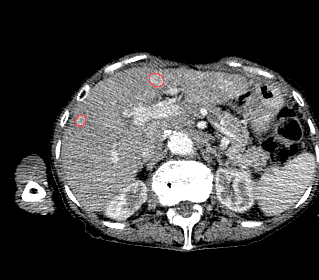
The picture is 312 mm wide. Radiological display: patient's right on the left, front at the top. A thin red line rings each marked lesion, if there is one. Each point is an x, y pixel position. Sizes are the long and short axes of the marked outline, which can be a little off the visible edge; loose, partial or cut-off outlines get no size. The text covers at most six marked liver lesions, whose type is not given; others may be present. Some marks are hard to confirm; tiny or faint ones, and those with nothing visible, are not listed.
CT abdomen, axial slice, liver window.
Two marked liver lesions are seen on this slice. (1) Hyperattenuating lesion, 14 x 11 mm, in the liver, at (155, 79). (2) Hyperattenuating lesion, 10 x 8 mm, in the right lobe, at (80, 121). Lesion 1 measures about 100 HU against about 70 HU in the liver around it.